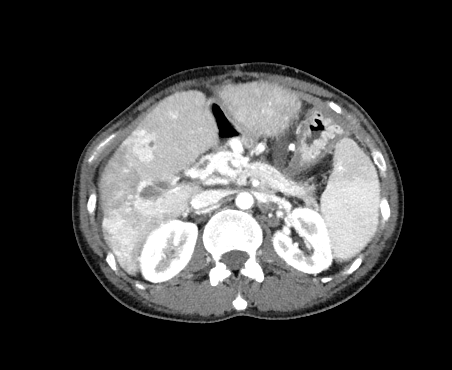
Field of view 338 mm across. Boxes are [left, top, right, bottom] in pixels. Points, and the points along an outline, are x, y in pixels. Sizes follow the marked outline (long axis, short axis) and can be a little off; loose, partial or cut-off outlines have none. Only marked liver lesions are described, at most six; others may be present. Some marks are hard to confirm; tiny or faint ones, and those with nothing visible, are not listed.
Abdominal CT, axial image, soft-tissue window.
Findings: Two marked liver lesions are seen on this slice. (1) Lobulated hypoattenuating lesion, in the right liver lobe, at (122, 178). (2) Hypoattenuating lesion in the right hepatic lobe, at (150, 144). Lesion 1 is hypoattenuating to the liver parenchyma by about 30 HU (130 versus 160 HU). It is heterogeneous, ranging from about 75 to 165 HU. It could be a cluster of lesions or two adjacent lesions that have merged.
Conclusion: Multiple liver lesions in the right lobe.